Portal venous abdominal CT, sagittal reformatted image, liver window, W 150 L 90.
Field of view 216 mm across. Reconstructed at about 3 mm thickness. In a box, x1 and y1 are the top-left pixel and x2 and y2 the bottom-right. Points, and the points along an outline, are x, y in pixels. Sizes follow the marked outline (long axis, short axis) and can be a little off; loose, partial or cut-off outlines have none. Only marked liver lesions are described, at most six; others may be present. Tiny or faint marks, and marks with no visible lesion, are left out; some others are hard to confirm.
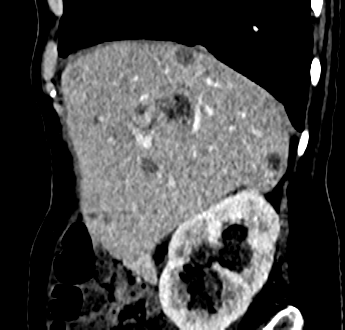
On this image: This plane shows six marked areas, which belong to five liver lesions. (1a) Round hypoattenuating part, 24 by 20 mm, in the right hepatic lobe, outline 172,93 183,93 190,101 192,116 186,125 177,125 173,122 166,121 159,111 160,99 166,94. (2) 12 by 11 mm hypoattenuating focal lesion in the right liver lobe, subcapsular, outline 181,48 187,48 191,51 193,56 190,63 187,63 186,65 180,63 176,57 177,51. (3) Round hypoattenuating, poorly enhancing lesion, 12 by 10 mm, in the right hepatic lobe, toward the back, outline 269,154 278,154 282,158 282,164 278,170 270,169 267,161. (4) 11 by 9 mm rounded hypoattenuating focal lesion in the right liver lobe, outline 144,158 149,158 155,163 157,169 154,172 145,173 141,169 141,163. (1b) 8 by 6 mm hypoattenuating part in the liver, within x1=136 y1=104 x2=146 y2=114. (5) Hypoattenuating lesion, in the liver, at (89, 215). Part 1a's attenuation is about 60 HU; the adjacent liver is about 100 HU. It enhances only in part, measuring from about 35 to 85 HU.
Summary: Multiple liver lesions, up to 2.4 cm here. All are hypoattenuating to the liver.